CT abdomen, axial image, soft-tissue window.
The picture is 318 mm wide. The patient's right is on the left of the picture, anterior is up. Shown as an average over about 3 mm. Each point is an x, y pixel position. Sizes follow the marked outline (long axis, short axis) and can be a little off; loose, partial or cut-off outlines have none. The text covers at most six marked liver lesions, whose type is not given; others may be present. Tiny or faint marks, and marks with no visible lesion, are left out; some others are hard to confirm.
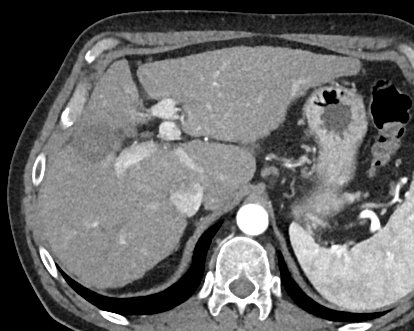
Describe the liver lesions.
There is a rounded hypoattenuating mass in the right lobe, measuring about 3.6 x 3.1 cm.
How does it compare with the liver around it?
It is hypoattenuating to the liver parenchyma by about 25 HU (35 versus 60 HU).